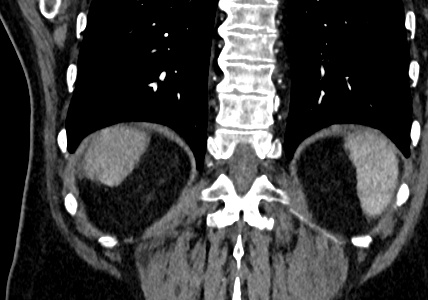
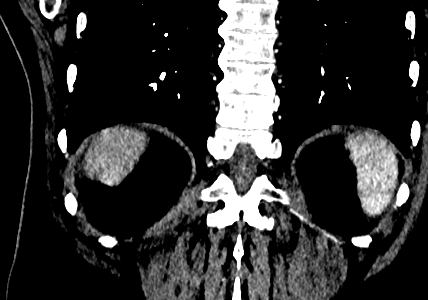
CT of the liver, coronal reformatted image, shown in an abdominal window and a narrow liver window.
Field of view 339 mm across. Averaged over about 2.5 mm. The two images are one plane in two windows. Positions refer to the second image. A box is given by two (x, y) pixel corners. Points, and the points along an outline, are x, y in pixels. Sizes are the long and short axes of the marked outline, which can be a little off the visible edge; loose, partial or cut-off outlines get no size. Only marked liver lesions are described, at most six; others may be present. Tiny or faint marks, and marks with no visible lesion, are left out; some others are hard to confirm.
{"findings": "A hyperattenuating lesion is seen in the right lobe.", "appearance": "It measures about 90 HU against about 65 HU in the liver around it.", "position": "(110, 177).", "impression": "Hyperattenuating lesion in the right lobe on this plane."}